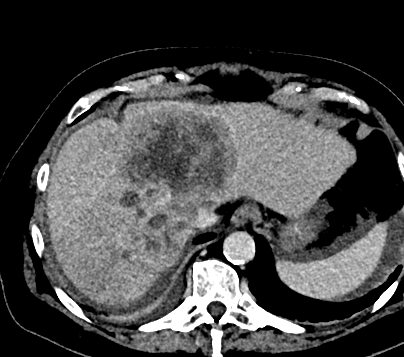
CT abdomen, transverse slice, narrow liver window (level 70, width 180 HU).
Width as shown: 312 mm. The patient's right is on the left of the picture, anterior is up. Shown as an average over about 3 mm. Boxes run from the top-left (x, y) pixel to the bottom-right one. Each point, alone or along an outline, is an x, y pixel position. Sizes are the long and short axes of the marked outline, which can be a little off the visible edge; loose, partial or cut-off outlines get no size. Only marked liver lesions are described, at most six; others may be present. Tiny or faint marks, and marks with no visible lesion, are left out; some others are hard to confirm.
There is a lobulated hypoattenuating lesion in the liver, measuring about 119 x 86 mm overall. It is hypoattenuating to the liver parenchyma by about 35 HU (50 versus 85 HU). Its attenuation is heterogeneous, from about 20 to 80 HU. It may consist of adjoining lesions. It lies within (117, 110) to (236, 257).